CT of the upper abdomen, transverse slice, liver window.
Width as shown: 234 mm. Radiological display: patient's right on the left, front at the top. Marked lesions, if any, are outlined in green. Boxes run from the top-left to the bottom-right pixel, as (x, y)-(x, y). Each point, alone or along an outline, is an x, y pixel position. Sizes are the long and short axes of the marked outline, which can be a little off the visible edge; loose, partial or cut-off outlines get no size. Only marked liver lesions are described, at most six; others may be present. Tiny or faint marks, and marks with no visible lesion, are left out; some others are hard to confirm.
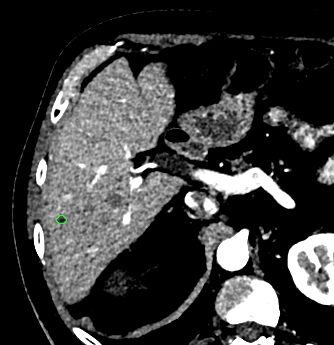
- Findings: A hypoattenuating lesion is seen in the right lobe; it measures about 6 mm on this slice. At this size it is too small to characterize.
- Impression: Hypoattenuating lesion in the right lobe, 6 mm on this slice.